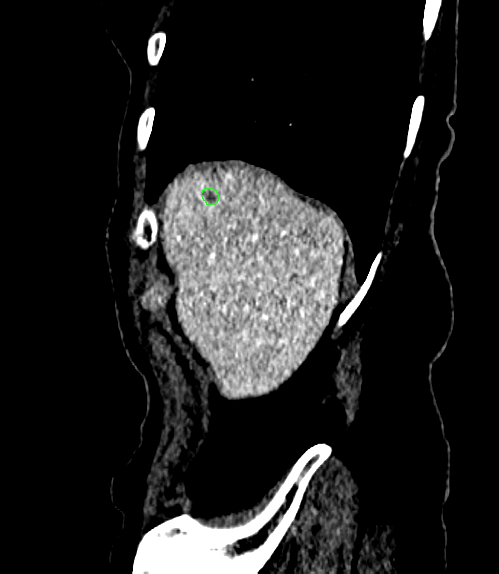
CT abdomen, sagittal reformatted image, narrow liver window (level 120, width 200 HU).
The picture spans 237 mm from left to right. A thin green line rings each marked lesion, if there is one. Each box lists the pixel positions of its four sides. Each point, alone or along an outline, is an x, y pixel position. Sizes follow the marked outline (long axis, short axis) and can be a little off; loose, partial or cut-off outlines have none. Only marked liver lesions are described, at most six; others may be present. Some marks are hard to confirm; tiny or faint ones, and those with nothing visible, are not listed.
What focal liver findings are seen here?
This plane shows a hypoattenuating lesion in the right lobe, about 8 mm. It is too small to characterize.